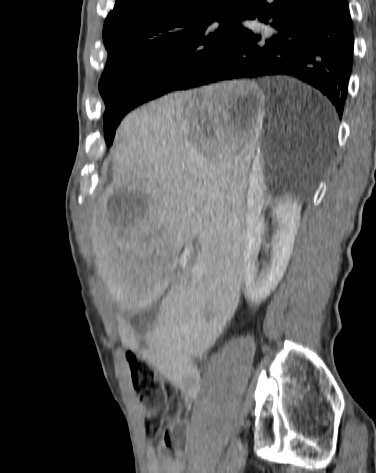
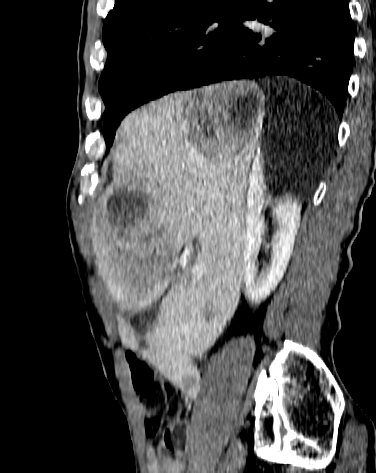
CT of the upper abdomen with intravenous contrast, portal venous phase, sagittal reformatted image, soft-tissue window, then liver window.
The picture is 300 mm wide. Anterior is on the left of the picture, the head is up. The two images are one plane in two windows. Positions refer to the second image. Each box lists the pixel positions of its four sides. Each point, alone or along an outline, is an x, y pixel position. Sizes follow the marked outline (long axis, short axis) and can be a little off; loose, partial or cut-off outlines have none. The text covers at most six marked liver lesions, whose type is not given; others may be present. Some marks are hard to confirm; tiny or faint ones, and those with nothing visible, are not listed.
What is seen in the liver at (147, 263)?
Large faintly hypoattenuating mass lesion in the liver. It is hypoattenuating to the liver parenchyma by about 15 HU (70 versus 85 HU). It is partially enhancing, ranging from about 30 to 90 HU.
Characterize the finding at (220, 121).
Hypoattenuating mass mostly in the right hepatic lobe, subcapsular, about 68 by 62 mm. It is hypoattenuating to the liver parenchyma by about 35 HU (65 versus 100 HU). It is partially enhancing, ranging from about 20 to 90 HU.
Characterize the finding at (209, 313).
Rounded hypoattenuating lesion in the right liver lobe, about 13 by 12 mm. Its attenuation is about 75 HU; the adjacent liver is about 105 HU.